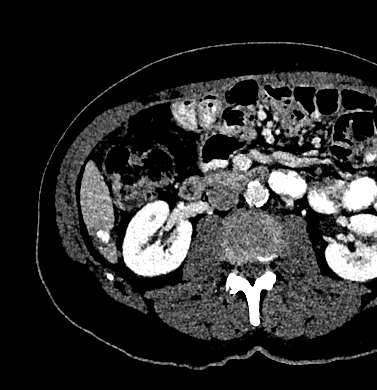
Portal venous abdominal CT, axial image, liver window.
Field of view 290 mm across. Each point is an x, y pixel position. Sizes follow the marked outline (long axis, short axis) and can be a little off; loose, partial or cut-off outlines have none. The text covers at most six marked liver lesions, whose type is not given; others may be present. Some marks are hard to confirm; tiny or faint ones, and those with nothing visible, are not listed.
This slice shows a hyperattenuating focal lesion in the right hepatic lobe, subcapsular, about 15 x 14 mm. It measures about 150 HU against about 110 HU in the liver around it.